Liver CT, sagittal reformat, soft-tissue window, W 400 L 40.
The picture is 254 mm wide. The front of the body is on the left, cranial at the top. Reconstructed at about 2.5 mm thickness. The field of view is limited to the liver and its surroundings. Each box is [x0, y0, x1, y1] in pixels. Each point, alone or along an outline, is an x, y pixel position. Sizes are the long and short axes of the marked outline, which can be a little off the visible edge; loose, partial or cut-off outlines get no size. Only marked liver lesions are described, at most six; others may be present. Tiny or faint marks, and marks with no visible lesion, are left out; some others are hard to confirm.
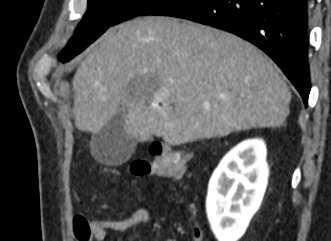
On this image: A hypoattenuating mass is seen in the right liver lobe; it measures about 3.2 x 2.3 cm on this plane. It is hypoattenuating to the liver parenchyma by about 30 HU (35 versus 65 HU). Its bounding box is [124, 73, 160, 103].
IMPRESSION: Hypoattenuating mass, 3.2 cm, in the right liver lobe.